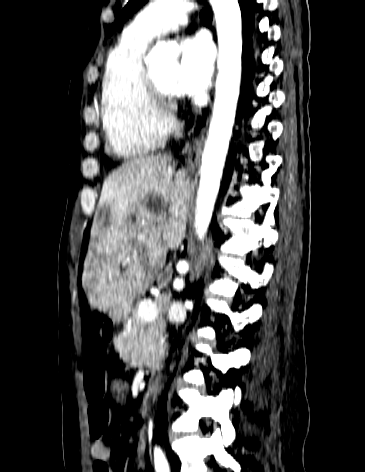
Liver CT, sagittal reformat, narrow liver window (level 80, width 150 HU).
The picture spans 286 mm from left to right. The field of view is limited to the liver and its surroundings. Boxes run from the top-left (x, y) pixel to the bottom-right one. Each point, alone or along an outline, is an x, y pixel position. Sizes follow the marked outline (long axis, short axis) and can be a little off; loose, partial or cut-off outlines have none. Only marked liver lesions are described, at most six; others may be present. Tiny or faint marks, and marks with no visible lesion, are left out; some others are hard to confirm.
This plane shows two marked liver lesions. (1) Large hypoattenuating lesion, in the liver, at (149, 216). (2) 20 x 12 mm hypoattenuating lesion in the left lobe, within (97, 204) to (111, 229). Lesion 1 measures about 90 HU against about 110 HU in the liver around it. Its attenuation is heterogeneous, from about 50 to 110 HU. It may consist of adjoining lesions.